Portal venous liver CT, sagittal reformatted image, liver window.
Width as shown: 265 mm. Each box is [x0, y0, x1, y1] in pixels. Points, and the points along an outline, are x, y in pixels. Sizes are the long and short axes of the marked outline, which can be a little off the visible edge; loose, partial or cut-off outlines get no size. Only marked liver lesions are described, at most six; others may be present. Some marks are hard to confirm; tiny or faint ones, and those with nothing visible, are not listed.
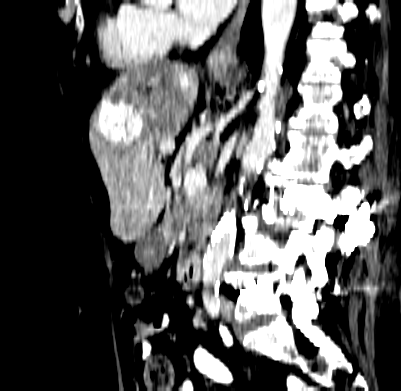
Findings: This plane shows a large lesion with heterogeneous enhancement in the left lobe, subcapsular. It lies at (147, 102).
Summary: Large lesion with heterogeneous enhancement in the left lobe on this plane.